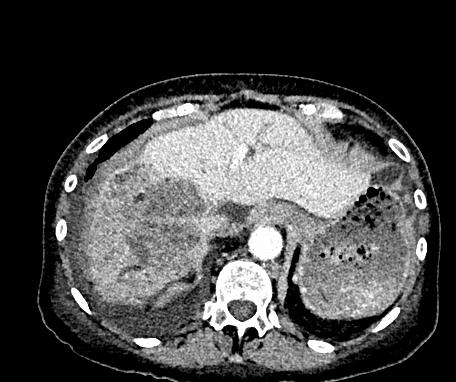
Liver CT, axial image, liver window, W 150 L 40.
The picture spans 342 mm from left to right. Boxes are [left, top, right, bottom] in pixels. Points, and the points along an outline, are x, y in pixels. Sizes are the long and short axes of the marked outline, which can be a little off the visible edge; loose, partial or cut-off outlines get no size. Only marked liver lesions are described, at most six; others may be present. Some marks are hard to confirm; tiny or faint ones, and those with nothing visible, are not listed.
FINDINGS: Large slightly hypoattenuating lesion mainly in the right lobe. Its attenuation is about 45 HU; the adjacent liver is about 60 HU. Location on the image: (159, 214).
Impression: Large slightly hypoattenuating lesion mainly in the right lobe on this slice.